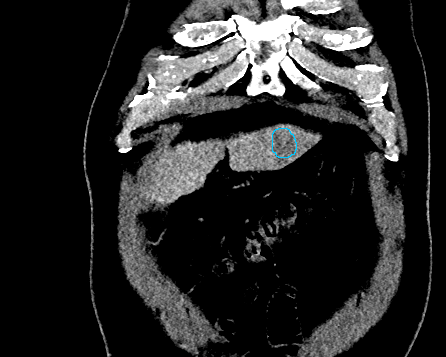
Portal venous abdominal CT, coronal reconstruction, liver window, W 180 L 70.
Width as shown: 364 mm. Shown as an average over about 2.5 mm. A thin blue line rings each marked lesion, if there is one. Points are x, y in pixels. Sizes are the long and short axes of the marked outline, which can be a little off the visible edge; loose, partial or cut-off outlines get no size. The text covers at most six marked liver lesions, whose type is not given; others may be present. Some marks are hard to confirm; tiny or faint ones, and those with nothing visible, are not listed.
- Findings: This plane shows a round mildly hypoattenuating focal lesion in the left liver lobe, about 2.4 x 2.0 cm.
- Appearance: It measures about 60 HU against about 75 HU in the liver around it.
- Impression: Round mildly hypoattenuating focal lesion in the left liver lobe, up to 2.4 cm here.